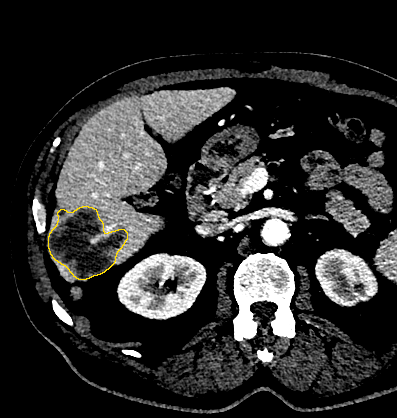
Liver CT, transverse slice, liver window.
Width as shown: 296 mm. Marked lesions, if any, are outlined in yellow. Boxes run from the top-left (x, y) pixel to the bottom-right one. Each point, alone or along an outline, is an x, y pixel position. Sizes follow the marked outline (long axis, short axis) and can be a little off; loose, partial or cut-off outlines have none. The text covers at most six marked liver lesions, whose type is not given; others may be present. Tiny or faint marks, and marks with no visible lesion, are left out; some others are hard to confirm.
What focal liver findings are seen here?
A hypoattenuating lesion is seen in the right lobe, subcapsular; it measures about 59 x 51 mm on this slice.
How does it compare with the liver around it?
It is hypoattenuating to the liver parenchyma by about 70 HU (35 versus 105 HU). Its attenuation is heterogeneous, from about 15 to 80 HU.